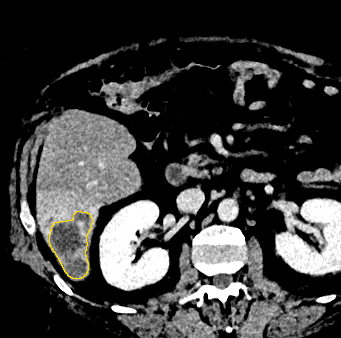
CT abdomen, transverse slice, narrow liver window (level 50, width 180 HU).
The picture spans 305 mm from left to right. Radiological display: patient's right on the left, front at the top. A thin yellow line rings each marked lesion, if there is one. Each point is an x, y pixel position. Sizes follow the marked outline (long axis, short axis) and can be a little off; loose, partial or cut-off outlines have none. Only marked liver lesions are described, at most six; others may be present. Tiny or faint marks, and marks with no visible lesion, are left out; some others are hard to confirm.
Findings: There is a hypoattenuating mass lesion in the right lobe, posteriorly, subcapsular, measuring about 59 by 33 mm. It is hypoattenuating to the liver parenchyma by about 30 HU (35 versus 65 HU). It is heterogeneous, ranging from about 10 to 75 HU.
Conclusion: Hypoattenuating mass lesion, 5.9 cm, in the right lobe.